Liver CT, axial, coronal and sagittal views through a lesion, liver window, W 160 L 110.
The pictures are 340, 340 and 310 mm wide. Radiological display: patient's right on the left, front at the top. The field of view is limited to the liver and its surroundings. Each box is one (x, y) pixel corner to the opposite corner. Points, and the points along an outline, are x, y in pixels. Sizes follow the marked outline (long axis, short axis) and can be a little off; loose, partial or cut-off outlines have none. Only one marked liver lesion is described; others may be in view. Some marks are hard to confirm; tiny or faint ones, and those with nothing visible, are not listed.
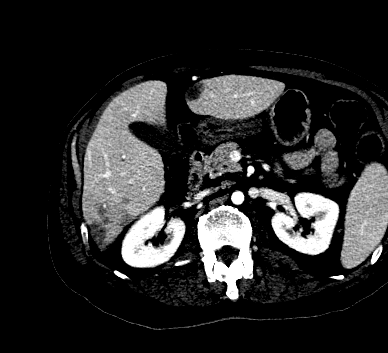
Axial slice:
This slice shows an ovoid hypoattenuating focal lesion in the left liver lobe, abutting the liver capsule, about 1.5 x 1.0 cm. Its attenuation is about 40 HU; the adjacent liver is about 125 HU. It lies within (186, 86) to (200, 99).
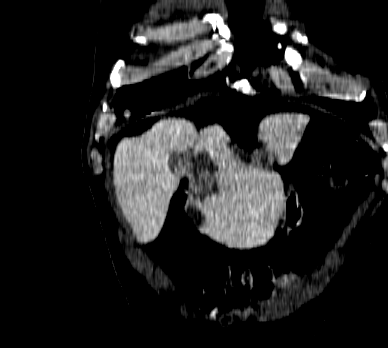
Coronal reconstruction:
2.0 x 1.0 cm. Location on the image: (187, 205) to (203, 224).
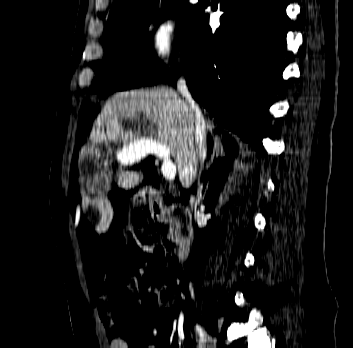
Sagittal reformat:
1.8 x 1.1 cm. Location on the image: (87, 205) to (99, 224).
Summary: The lesion spans 17 mm transverse, 13 mm anteroposterior and 18 mm craniocaudal, volume about 1.5 mL.